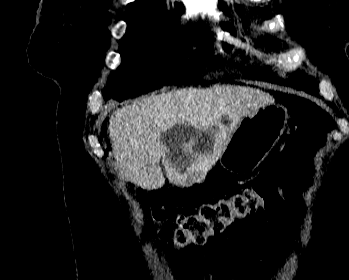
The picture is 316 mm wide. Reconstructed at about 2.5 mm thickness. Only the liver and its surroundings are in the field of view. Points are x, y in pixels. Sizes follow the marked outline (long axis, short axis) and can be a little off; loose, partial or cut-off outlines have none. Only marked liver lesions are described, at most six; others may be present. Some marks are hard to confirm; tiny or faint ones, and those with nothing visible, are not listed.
CT of the liver with intravenous contrast, portal venous phase, coronal reformatted image, liver window, W 180 L 60.
Two marked liver lesions are seen on this plane. (1) Hypoattenuating lesion, 58 x 43 mm, in the left lobe, at (186, 144). (2) Rounded hypoattenuating lesion, 11 x 10 mm, in the left hepatic lobe, at (225, 120). Lesion 1 is hypoattenuating to the liver parenchyma by about 50 HU (30 versus 80 HU).